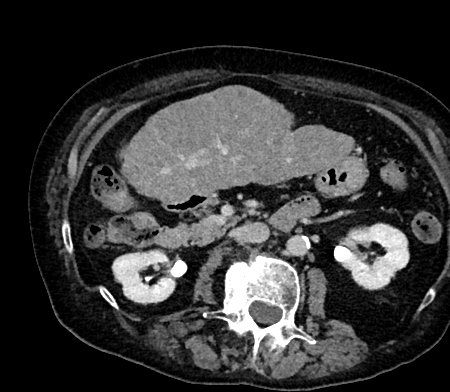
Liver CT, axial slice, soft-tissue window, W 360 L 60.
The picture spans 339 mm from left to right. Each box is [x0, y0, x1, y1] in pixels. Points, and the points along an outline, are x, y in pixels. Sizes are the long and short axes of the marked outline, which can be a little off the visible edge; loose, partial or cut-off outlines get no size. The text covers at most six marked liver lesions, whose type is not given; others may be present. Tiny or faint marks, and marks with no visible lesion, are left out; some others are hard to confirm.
- Findings: Hypoattenuating focal lesion in the left hepatic lobe, about 5 mm. It is too small to characterize.
- Position: Its bounding box is [238, 90, 243, 95].
- Impression: Hypoattenuating focal lesion in the left hepatic lobe, up to 5 mm here.